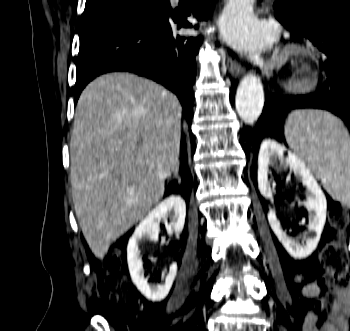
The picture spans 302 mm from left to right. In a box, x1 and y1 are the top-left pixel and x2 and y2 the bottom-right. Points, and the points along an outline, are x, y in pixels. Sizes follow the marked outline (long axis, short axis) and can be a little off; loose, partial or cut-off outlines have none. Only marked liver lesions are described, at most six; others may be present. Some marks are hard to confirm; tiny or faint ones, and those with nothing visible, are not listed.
CT of the upper abdomen, portal venous phase, coronal reconstruction, narrow liver window (level 100, width 200 HU).
FINDINGS: A hypoattenuating lesion is seen in the right liver lobe. Location on the image: (139, 141).
IMPRESSION: Hypoattenuating lesion in the right liver lobe on this plane.